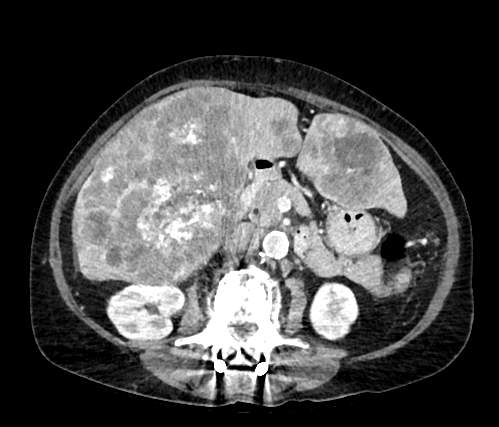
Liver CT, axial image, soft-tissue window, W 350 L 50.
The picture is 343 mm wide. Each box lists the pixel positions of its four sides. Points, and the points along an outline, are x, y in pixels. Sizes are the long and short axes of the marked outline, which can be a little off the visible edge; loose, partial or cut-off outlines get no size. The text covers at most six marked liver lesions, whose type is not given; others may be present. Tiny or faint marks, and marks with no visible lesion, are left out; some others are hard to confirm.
- Findings: One marked liver lesion appears as three separate parts on this slice. (1a) Heterogeneous part, 14.2 x 10.4 cm, in the liver, within left=85, top=84, right=244, bottom=284. (1b) Hypoattenuating part, 6.1 x 5.3 cm, in the left lobe, within left=309, top=125, right=393, bottom=206. (1c) 2.8 x 1.6 cm hypoattenuating part in the left liver lobe, within left=271, top=113, right=298, bottom=153.
- Appearance: Part 1a is heterogeneous, ranging from about 65 to 185 HU.